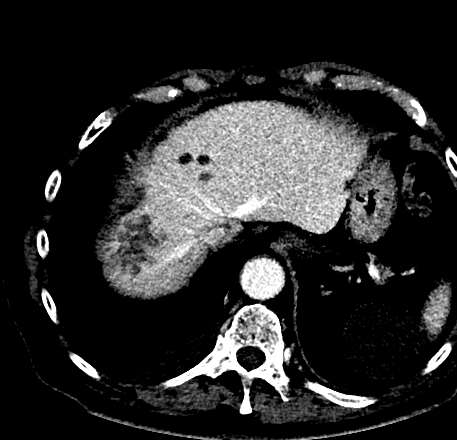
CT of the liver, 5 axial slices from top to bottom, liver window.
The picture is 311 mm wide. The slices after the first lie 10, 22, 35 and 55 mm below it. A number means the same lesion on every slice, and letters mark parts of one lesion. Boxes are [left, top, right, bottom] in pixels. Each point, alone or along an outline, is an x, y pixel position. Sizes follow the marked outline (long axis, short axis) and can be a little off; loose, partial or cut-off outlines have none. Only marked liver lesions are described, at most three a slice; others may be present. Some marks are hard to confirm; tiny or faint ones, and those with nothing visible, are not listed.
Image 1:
Four marked liver lesions are seen on this slice. (1) 44 x 35 mm hypoattenuating lesion in the right lobe, within [105, 214, 164, 275]. (2) Hypoattenuating lesion, 9 x 7 mm, in the liver, within [179, 153, 191, 164]. (3) 8 mm hypoattenuating lesion in the left lobe, within [197, 155, 209, 164]. Lesion 3 is too small to characterize. Lesion 1 is hypoattenuating to the liver parenchyma by about 45 HU (75 versus 120 HU). It is heterogeneous, ranging from about 50 to 110 HU.
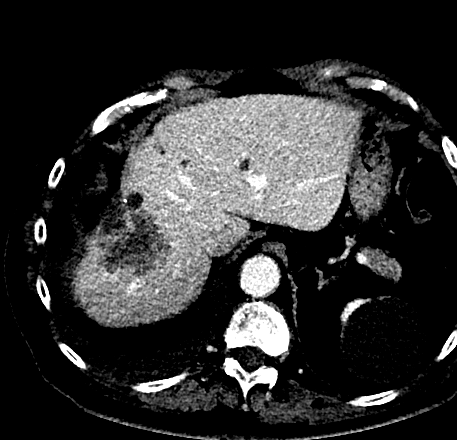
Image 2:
Three focal liver lesions are marked on this slice. (1) Hypoattenuating lesion, mainly in the right lobe, at (132, 245). (4) Hypoattenuating lesion, 8 x 6 mm, in the left hepatic lobe, within [240, 159, 248, 170]. (2) Hypoattenuating focal lesion in the liver, at (184, 162). It is larger on the slices above. At this size, lesion 4 is too small to characterize. Lesion 1 measures about 70 HU against about 120 HU in the liver around it. Its attenuation is heterogeneous, from about 35 to 105 HU.
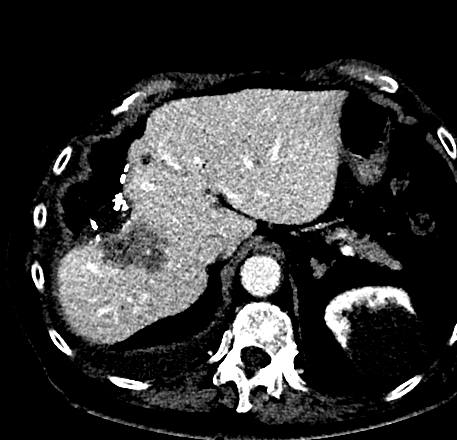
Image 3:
Two focal liver lesions are marked on this slice. (1) Hypoattenuating mass in the right liver lobe, at (139, 246). (5) Hypoattenuating lesion, 7 mm, in the liver, within [141, 155, 150, 164]. At this size, lesion 5 is too small to characterize. Lesion 1's attenuation is about 80 HU; the adjacent liver is about 125 HU. Its attenuation is heterogeneous, from about 50 to 105 HU.
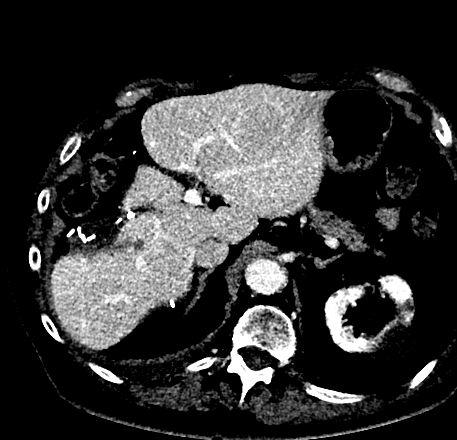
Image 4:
(1) There is a hypoattenuating focal lesion in the right liver lobe. It is larger on the slices above. It is hypoattenuating to the liver parenchyma by about 50 HU (80 versus 130 HU). Position: (138, 245).
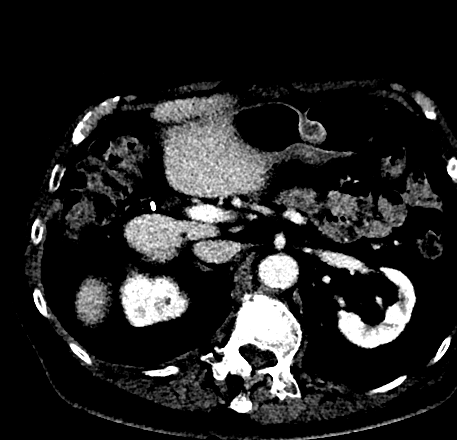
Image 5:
(6) This slice shows a hypoattenuating lesion in the liver, about 4 mm. At this size it is too small to characterize. Location on the image: [181, 233, 186, 237].
Impression: Seven marked liver lesions are seen on these slices in both lobes.